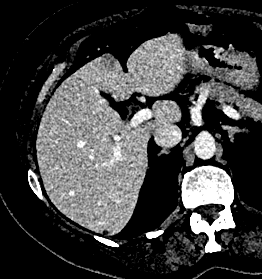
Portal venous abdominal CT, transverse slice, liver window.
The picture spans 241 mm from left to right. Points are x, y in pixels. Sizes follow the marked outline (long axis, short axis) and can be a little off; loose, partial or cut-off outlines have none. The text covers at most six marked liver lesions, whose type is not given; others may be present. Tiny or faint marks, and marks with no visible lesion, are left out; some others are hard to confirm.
Findings: Two marked liver lesions are seen on this slice. (1) 1.5 x 1.2 cm hypoattenuating lesion in the right lobe, toward the front, at (108, 62). (2) Hypoattenuating lesion, 0.5 cm, in the right liver lobe, posteriorly, at (105, 233). At this size, lesion 2 is too small to characterize. Lesion 1 measures about 80 HU against about 110 HU in the liver around it.
Summary: Two liver lesions in the right lobe, the largest 1.5 cm on this slice.